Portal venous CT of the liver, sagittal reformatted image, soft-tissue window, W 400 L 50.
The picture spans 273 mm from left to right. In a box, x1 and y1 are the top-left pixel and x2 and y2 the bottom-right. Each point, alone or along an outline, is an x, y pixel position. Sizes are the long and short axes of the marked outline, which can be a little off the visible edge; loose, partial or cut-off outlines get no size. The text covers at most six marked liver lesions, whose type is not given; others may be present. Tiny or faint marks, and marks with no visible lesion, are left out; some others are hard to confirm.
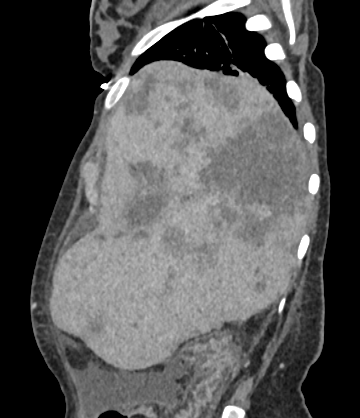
FINDINGS: This plane shows at least 11 marked areas, which belong to at least six liver lesions. (1a) 105 x 79 mm hypoattenuating part in the right liver lobe, within x1=198 y1=111 x2=302 y2=247. (1b) Large poorly enhancing, hypoattenuating part in the right liver lobe, at (152, 196). (1c) Hypoattenuating part in the right hepatic lobe, at (204, 255). (1d) Hypoattenuating, poorly enhancing part, 35 x 20 mm, in the right liver lobe, subcapsular, within x1=202 y1=74 x2=239 y2=110. (2) Poorly enhancing, hypoattenuating mass in the right lobe, 37 x 22 mm overall, within x1=123 y1=74 x2=157 y2=115. (1e) Lobulated poorly enhancing, hypoattenuating part in the right hepatic lobe, 30 x 22 mm overall, within x1=174 y1=113 x2=206 y2=151. Part 1a is hypoattenuating to the liver parenchyma by about 50 HU (45 versus 95 HU). It enhances only in part, measuring from about 25 to 80 HU.
Summary: Multiple liver lesions in the right lobe. All are hypoattenuating to the liver.